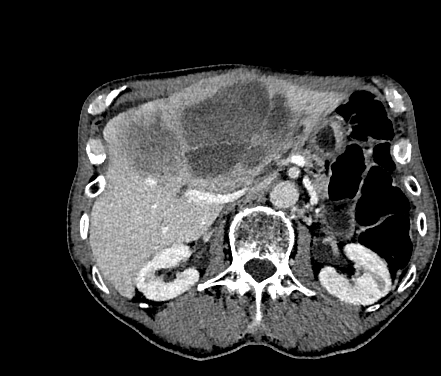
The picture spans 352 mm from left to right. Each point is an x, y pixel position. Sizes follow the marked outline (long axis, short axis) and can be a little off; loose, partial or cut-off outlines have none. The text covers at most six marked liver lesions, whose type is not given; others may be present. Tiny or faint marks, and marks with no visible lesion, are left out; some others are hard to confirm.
Portal venous liver CT, transverse slice, narrow liver window (level 70, width 180 HU).
FINDINGS: There is a hypoattenuating, poorly enhancing lesion in the liver, measuring about 143 by 72 mm. It is hypoattenuating to the liver parenchyma by about 40 HU (50 versus 90 HU).
Conclusion: Hypoattenuating, poorly enhancing lesion in the liver, up to 14.3 cm here.